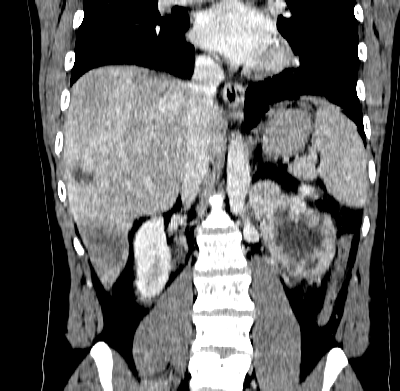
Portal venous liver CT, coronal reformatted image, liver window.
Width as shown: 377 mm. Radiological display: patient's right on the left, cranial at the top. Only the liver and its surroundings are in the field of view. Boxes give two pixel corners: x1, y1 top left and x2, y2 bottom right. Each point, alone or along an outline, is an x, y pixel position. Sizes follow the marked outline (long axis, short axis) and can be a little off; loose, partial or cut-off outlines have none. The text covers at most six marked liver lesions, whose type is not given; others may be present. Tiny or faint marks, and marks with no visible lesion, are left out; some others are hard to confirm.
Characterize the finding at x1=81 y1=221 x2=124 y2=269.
Hypoattenuating mass lesion in the right lobe, about 5.3 x 3.4 cm. Its attenuation is about 55 HU; the adjacent liver is about 80 HU.
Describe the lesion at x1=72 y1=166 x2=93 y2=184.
Poorly enhancing, hypoattenuating lesion in the right lobe, about 2.2 x 1.8 cm. It measures about 45 HU against about 90 HU in the liver around it.